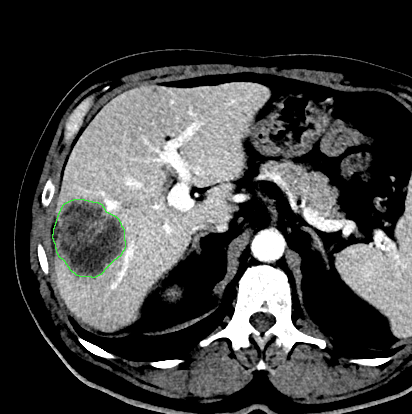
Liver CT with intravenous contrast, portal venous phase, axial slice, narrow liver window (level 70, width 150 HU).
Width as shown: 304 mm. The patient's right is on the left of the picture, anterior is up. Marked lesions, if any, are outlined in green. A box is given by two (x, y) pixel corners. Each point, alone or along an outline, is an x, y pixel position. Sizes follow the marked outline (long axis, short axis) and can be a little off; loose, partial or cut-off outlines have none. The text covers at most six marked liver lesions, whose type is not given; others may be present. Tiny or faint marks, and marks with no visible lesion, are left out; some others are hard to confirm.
FINDINGS: Rounded hypoattenuating, poorly enhancing lesion in the right liver lobe, about 58 by 51 mm. Its attenuation is about 40 HU; the adjacent liver is about 95 HU.
Conclusion: Rounded hypoattenuating, poorly enhancing lesion, 5.8 cm, in the right liver lobe.